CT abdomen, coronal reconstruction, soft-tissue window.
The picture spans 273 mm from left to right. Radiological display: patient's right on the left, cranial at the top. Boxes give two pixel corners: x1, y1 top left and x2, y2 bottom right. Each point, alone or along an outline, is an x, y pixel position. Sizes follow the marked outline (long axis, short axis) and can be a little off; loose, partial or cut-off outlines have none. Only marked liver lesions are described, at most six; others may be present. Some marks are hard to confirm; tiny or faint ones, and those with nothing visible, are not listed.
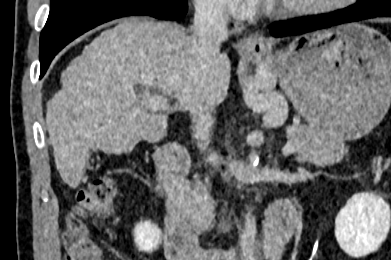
{"findings": "This plane shows a hypoattenuating focal lesion in the right lobe, about 8 mm. It is too small to characterize.", "position": "Its edge follows 136,84 142,84 144,86 144,91 141,93 136,93 134,91.", "impression": "Hypoattenuating focal lesion in the right lobe, up to 8 mm here."}